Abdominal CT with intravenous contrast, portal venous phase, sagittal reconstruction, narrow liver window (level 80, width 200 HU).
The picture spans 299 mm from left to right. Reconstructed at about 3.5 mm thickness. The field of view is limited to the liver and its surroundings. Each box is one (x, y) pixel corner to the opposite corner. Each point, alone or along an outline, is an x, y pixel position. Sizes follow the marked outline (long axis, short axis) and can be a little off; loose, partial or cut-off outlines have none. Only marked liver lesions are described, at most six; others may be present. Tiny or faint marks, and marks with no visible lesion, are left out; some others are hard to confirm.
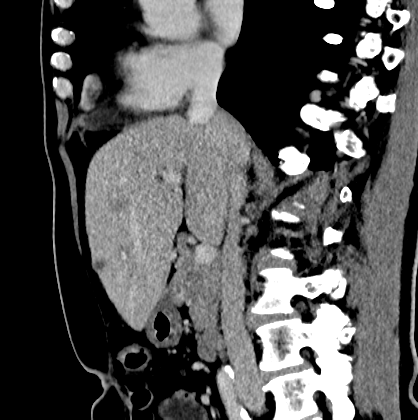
{"findings": "This plane shows a hypoattenuating lesion in the left hepatic lobe, subcapsular, about 0.8 cm. It is too small to characterize.", "position": "It lies within (95, 260) to (105, 269).", "impression": "Hypoattenuating lesion in the left hepatic lobe, up to 8 mm here."}